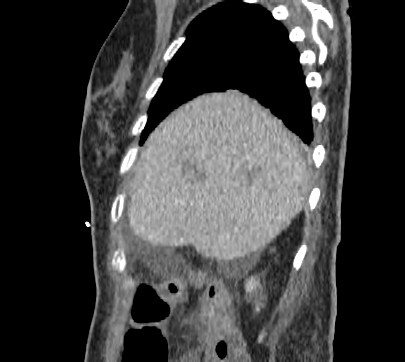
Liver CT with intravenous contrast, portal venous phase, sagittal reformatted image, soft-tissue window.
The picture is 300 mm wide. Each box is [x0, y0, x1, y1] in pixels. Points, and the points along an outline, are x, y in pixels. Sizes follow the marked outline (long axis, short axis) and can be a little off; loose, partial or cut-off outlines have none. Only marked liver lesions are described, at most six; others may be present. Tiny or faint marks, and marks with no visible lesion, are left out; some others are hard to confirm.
FINDINGS: Two focal liver lesions are marked on this plane. (1) Oval poorly enhancing, hypoattenuating focal lesion, 22 x 16 mm, in the right hepatic lobe, within [182, 159, 205, 183]. (2) Hypoattenuating, poorly enhancing focal lesion, 16 x 14 mm, in the right liver lobe, within [242, 165, 261, 183]. Lesion 1 is hypoattenuating to the liver parenchyma by about 35 HU (60 versus 95 HU).
IMPRESSION: Multiple liver lesions in the right lobe, up to 2.2 cm here.